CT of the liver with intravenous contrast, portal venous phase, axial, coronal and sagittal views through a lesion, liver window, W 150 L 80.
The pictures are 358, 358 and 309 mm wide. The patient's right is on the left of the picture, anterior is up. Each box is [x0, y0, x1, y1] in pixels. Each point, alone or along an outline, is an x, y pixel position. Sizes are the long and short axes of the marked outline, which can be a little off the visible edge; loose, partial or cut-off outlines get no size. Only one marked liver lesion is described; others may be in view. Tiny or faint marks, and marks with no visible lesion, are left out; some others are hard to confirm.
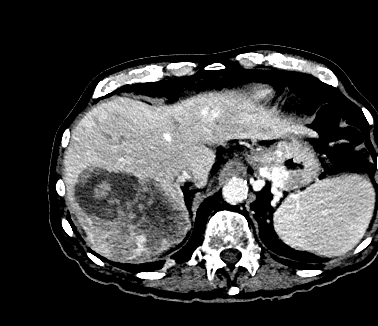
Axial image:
Large hypoattenuating, poorly enhancing lesion in the right hepatic lobe. Its attenuation is about 55 HU; the adjacent liver is about 105 HU. It lies at (132, 206).
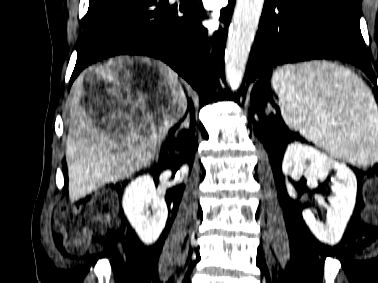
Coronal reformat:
102 x 92 mm. It lies within [80, 55, 183, 149].
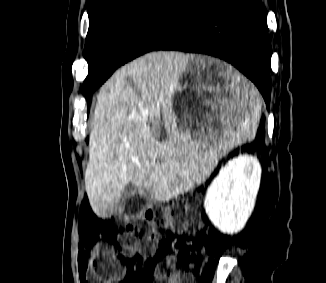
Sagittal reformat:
88 x 72 mm. Position: [173, 55, 249, 147].
IMPRESSION: Large hypoattenuating, poorly enhancing lesion in the right hepatic lobe.